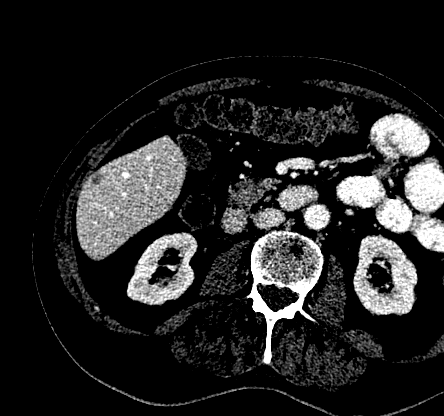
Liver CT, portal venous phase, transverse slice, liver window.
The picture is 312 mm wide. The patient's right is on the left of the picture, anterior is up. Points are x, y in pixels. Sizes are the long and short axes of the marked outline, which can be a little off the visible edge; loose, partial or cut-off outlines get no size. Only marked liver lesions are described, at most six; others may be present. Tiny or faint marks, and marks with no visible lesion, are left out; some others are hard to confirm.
FINDINGS: A hypoattenuating lesion is seen in the right hepatic lobe; it measures about 7 mm on this slice. It is too small to characterize. Position: (96, 179).
IMPRESSION: Hypoattenuating lesion in the right hepatic lobe, up to 7 mm here.